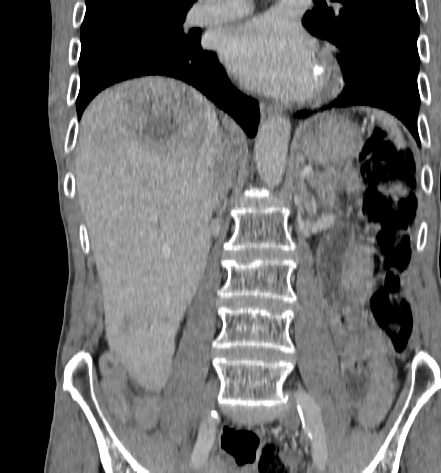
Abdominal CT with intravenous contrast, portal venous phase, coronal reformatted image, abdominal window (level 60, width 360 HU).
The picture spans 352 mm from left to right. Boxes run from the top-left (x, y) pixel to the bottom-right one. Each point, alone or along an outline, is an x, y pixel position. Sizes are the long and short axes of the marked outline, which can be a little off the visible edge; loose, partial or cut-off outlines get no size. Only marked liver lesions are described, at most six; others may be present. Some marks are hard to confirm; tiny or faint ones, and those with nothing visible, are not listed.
Description: Two marked liver lesions are seen on this plane. (1) 70 x 61 mm rounded hypoattenuating lesion in the right hepatic lobe, outline 142,83 155,83 156,85 184,83 184,87 189,88 201,100 204,105 208,132 195,152 178,159 170,159 162,157 161,154 154,154 150,149 137,142 126,124 125,103 132,97 135,88. (2) 18 x 14 mm hypoattenuating lesion in the right hepatic lobe, outline 123,315 133,315 133,317 136,320 136,327 132,334 122,334 120,332 119,323. Lesion 1's attenuation is about 70 HU; the adjacent liver is about 95 HU. It is partially enhancing, ranging from about 35 to 95 HU.
Conclusion: Two liver lesions in the right lobe, the largest 7.0 cm on this plane.